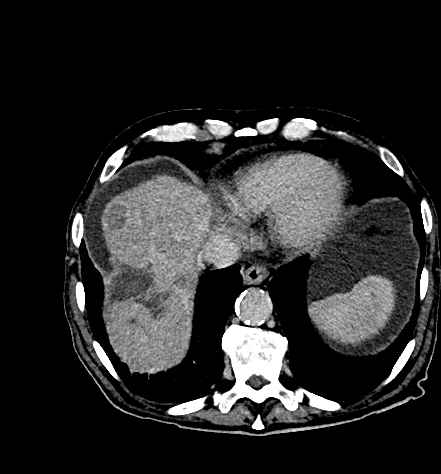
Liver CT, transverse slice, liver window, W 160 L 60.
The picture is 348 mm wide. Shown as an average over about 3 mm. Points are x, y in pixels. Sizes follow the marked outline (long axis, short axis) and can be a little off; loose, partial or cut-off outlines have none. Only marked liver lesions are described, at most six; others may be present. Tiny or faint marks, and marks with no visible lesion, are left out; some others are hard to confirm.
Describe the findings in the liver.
This slice shows at least three marked liver lesions. (1) Large heterogeneous lesion in the right liver lobe, at (150, 325). (2) Oval faintly hypoattenuating lesion, 2.2 x 1.6 cm, in the right hepatic lobe, at (116, 215). (3) Hypoattenuating lesion in the liver, at (215, 221). This slice passes near its upper end.